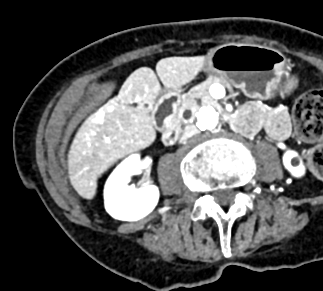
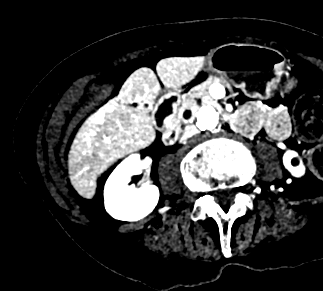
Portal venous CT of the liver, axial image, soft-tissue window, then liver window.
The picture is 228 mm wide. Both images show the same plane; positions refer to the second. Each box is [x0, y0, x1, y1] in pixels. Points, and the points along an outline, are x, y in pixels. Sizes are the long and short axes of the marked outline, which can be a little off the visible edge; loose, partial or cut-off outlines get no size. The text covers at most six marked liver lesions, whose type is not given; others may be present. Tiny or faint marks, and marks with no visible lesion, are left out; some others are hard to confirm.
There is a markedly hyperattenuating focal lesion in the right lobe, measuring about 9 by 6 mm. It contains markedly hyperattenuating material (over 300 HU) at (99, 116). Its outline runs through 97,110 102,110 103,112 102,119 100,121 95,120.